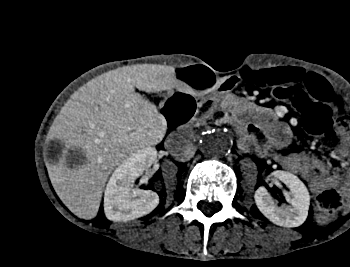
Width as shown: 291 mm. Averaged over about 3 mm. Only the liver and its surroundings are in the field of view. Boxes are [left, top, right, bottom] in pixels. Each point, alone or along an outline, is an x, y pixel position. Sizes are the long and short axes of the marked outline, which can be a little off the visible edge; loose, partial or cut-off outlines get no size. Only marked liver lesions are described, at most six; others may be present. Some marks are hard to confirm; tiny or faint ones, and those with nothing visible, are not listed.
Abdominal CT, axial slice, narrow liver window (level 90, width 150 HU).
Oval hypoattenuating mass lesion in the right hepatic lobe, about 38 x 22 mm. Its attenuation is about 60 HU; the adjacent liver is about 100 HU. Its outline runs through 55,138 62,140 68,146 75,146 82,149 86,156 85,163 77,168 69,168 62,162 55,164 48,163 43,157 42,149 47,141.